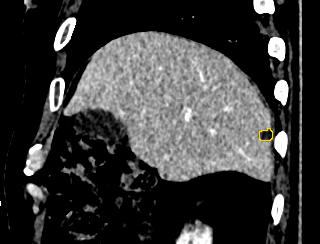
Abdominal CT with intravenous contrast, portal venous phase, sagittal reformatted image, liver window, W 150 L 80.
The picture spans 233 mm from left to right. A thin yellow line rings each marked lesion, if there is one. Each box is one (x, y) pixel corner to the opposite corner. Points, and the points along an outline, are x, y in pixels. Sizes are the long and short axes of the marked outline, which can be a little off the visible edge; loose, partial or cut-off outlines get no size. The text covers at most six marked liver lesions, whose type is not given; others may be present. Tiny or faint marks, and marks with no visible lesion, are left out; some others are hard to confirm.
This plane shows a round hypoattenuating focal lesion in the right hepatic lobe, posteriorly, about 10 x 8 mm. Its attenuation is about 20 HU; the adjacent liver is about 95 HU. It is well circumscribed.